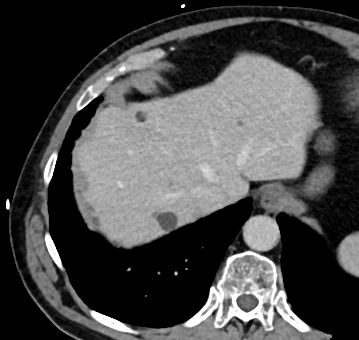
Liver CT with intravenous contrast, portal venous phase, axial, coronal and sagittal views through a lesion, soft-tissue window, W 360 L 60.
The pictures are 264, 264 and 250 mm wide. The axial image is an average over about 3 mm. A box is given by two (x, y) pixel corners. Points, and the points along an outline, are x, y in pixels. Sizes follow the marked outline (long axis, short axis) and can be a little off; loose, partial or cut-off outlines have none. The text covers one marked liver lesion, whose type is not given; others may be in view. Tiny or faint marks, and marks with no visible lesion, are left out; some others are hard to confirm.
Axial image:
Hypoattenuating focal lesion in the right hepatic lobe, subcapsular, about 1.8 x 1.4 cm. It measures about 5 HU against about 110 HU in the liver around it. It is well circumscribed. Its bounding box is (154, 212)-(176, 230).
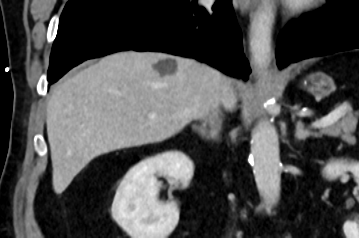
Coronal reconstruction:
1.8 x 1.4 cm. It lies within (153, 58)-(176, 76).
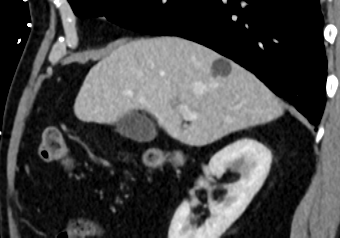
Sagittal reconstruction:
1.6 x 1.5 cm. It lies within (211, 58)-(230, 76).
Summary: The lesion spans 19 mm transverse, 16 mm anteroposterior and 14 mm craniocaudal, volume about 2.2 mL.